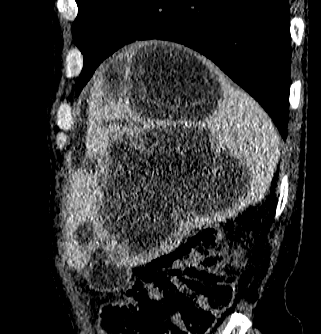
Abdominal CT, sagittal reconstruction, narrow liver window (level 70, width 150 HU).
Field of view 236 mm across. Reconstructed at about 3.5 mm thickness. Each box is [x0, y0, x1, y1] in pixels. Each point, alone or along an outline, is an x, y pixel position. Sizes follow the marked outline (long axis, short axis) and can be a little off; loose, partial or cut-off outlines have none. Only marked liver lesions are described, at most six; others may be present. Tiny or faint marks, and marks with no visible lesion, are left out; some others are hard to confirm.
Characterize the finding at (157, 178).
Large lobulated hypoattenuating lesion in the right liver lobe. Its attenuation is about 30 HU; the adjacent liver is about 80 HU. It may consist of adjoining lesions.
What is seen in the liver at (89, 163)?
Hypoattenuating focal lesion in the right lobe, anteriorly. It measures about 45 HU against about 85 HU in the liver around it.
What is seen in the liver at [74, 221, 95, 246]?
Rounded hypoattenuating lesion in the right hepatic lobe, toward the front, about 20 by 16 mm. Its attenuation is about 35 HU; the adjacent liver is about 80 HU.